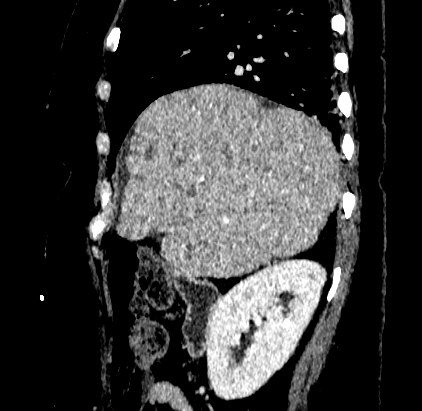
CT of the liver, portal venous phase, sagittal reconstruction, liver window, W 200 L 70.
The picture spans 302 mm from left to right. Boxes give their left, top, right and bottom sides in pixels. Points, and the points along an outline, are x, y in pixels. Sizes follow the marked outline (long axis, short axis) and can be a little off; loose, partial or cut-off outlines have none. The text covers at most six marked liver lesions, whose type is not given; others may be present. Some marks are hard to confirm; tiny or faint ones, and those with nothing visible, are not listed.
- Findings: This plane shows four marked liver lesions. (1) Hypoattenuating lesion, in the liver, at (139, 143). (2) Hypoattenuating lesion, in the right lobe, at (190, 248). (3) Hypoattenuating focal lesion, 5 mm, in the right liver lobe, within left=188, top=189, right=194, bottom=195. (4) Hypoattenuating lesion, 4 mm, in the right hepatic lobe, within left=202, top=242, right=206, bottom=245. Lesions 3 and 4 are too small to characterize.
- Appearance: Lesion 1 is hypoattenuating to the liver parenchyma by about 20 HU (75 versus 95 HU).
- Impression: Multiple liver lesions. All are hypoattenuating to the liver.